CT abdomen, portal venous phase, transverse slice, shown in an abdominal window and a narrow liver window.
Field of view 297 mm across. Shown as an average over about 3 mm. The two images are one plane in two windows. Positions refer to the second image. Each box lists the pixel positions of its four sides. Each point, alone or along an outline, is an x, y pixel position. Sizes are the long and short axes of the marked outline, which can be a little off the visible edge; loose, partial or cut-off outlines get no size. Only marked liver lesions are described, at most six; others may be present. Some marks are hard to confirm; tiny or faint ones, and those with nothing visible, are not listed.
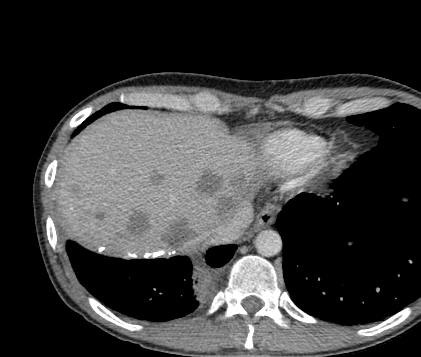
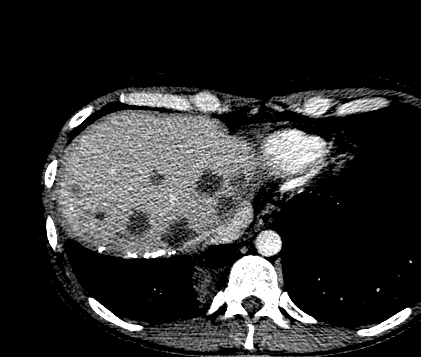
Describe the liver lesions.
Six focal liver lesions are marked on this slice. (1) Lobulated poorly enhancing, hypoattenuating lesion in the liver, 3.8 x 2.0 cm overall, outline (206, 171) (221, 176) (224, 181) (224, 188) (222, 192) (235, 195) (238, 198) (239, 206) (232, 217) (228, 219) (222, 219) (216, 211) (216, 197) (201, 193) (197, 190) (197, 182) (199, 177). (2) 2.3 x 1.9 cm poorly enhancing, hypoattenuating lesion in the liver, outline (182, 218) (187, 221) (189, 227) (194, 232) (194, 236) (179, 247) (170, 247) (163, 240) (163, 235) (171, 223). (3) Lobulated hypoattenuating, poorly enhancing lesion, in the liver, at (138, 224). It is larger on the slices below. (4) 1.0 x 0.9 cm hypoattenuating, poorly enhancing lesion in the liver, outline (153, 171) (157, 171) (162, 175) (162, 180) (157, 184) (154, 184) (150, 180) (150, 175). (5) 0.7 cm hypoattenuating lesion in the liver, within left=95, top=212, right=104, bottom=219. (6) Hypoattenuating lesion in the liver, at (75, 189). It is larger on the slices above. Lesion 5 is too small to characterize.
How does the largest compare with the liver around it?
Lesion 1 measures about 45 HU against about 90 HU in the liver around it. It may consist of adjoining lesions.